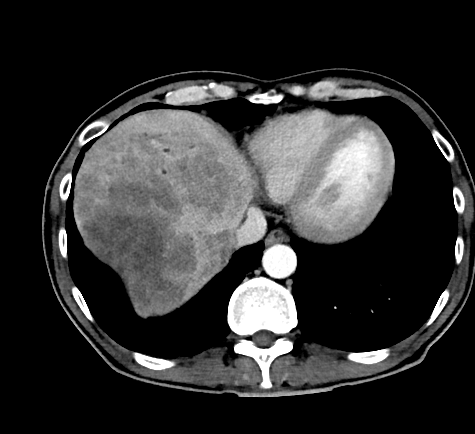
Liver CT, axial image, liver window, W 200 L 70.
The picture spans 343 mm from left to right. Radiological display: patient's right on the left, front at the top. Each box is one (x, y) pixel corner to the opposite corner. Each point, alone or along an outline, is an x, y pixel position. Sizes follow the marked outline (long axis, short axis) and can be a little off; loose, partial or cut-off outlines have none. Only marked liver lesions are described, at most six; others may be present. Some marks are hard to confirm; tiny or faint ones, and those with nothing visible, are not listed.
Findings: Large hypoattenuating mass lesion mostly in the right hepatic lobe. Its attenuation is about 60 HU; the adjacent liver is about 85 HU. Its outline is notched, as when neighboring lesions touch. Position: (134, 230).
IMPRESSION: Large hypoattenuating mass lesion mostly in the right hepatic lobe on this slice.